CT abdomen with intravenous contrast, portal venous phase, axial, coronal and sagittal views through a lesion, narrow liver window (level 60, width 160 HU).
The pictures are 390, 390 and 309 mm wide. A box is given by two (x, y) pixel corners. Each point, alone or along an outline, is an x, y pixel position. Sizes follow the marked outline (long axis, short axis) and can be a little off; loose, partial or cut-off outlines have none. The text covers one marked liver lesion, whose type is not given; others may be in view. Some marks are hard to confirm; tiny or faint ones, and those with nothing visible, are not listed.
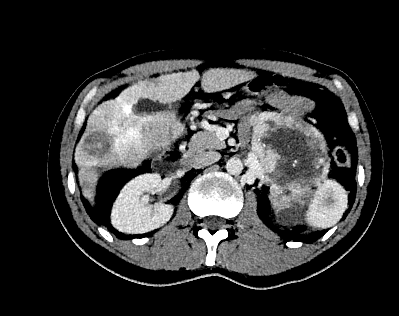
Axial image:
There is a round poorly enhancing, hypoattenuating lesion in the right liver lobe, measuring about 34 by 29 mm. It is hypoattenuating to the liver parenchyma by about 35 HU (55 versus 90 HU). Outline: (95, 129) (103, 129) (110, 134) (113, 138) (113, 144) (110, 153) (101, 158) (91, 155) (87, 155) (83, 153) (80, 148) (84, 135) (88, 131).
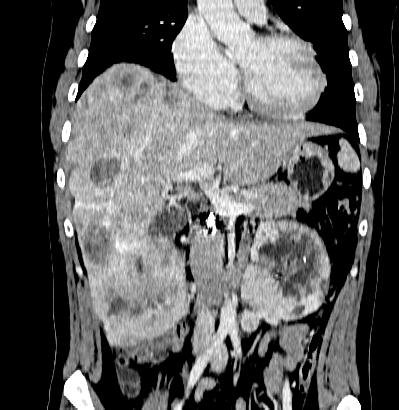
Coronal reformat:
45 by 31 mm. Outline: (88, 223) (99, 223) (110, 233) (111, 239) (113, 242) (113, 253) (112, 254) (112, 259) (106, 265) (95, 265) (94, 263) (92, 263) (91, 261) (86, 259) (84, 255) (81, 243) (81, 233) (83, 227) (85, 225) (87, 225).
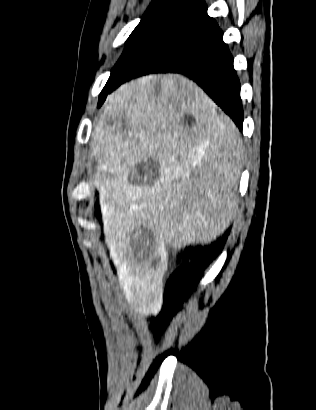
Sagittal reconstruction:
48 by 33 mm. Its edge follows (137, 223) (144, 223) (154, 233) (155, 241) (157, 244) (157, 253) (160, 256) (160, 261) (155, 269) (151, 269) (147, 265) (137, 265) (135, 269) (132, 271) (126, 259) (126, 252) (129, 249) (128, 231) (129, 229) (131, 229).
Conclusion: The lesion has a longest axial diameter of 35 mm over all slices, spans 50 mm from top to bottom and holds about 25 mL.